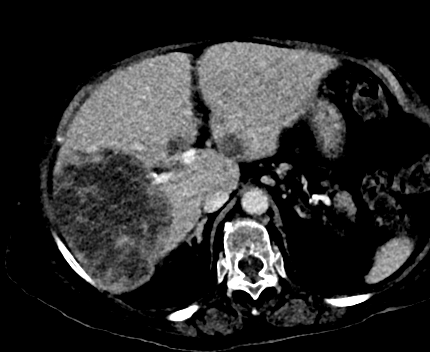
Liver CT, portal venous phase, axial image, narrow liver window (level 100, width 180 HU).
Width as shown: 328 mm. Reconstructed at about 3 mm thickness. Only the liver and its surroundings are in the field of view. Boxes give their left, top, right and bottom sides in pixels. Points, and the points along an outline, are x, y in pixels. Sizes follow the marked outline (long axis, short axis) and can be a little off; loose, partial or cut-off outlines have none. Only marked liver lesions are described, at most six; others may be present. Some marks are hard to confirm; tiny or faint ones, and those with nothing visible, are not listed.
Description: One marked liver lesion appears as three separate parts on this slice. (1a) 111 x 82 mm oval hypoattenuating part in the right lobe, within left=47, top=148, right=171, bottom=289. (1b) 22 x 18 mm hypoattenuating part in the liver, within left=218, top=134, right=246, bottom=158. (1c) 17 x 13 mm ovoid hypoattenuating part in the liver, within left=166, top=136, right=187, bottom=154. Part 1a's attenuation is about 50 HU; the adjacent liver is about 110 HU. It is partially enhancing, ranging from about 30 to 85 HU.